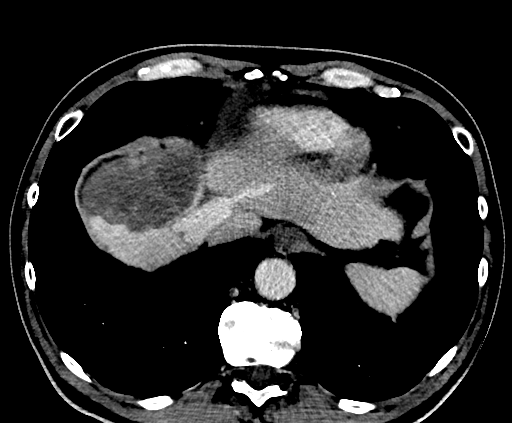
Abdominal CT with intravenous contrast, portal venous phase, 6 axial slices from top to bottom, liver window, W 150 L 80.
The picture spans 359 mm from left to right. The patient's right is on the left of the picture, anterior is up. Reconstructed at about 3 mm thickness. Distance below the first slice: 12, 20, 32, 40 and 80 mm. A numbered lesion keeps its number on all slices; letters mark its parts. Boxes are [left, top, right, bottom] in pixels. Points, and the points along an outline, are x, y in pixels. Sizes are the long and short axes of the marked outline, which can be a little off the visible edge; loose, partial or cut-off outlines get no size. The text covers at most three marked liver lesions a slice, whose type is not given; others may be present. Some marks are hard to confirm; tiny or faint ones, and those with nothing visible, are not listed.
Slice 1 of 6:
(1) This slice shows an oval poorly enhancing, hypoattenuating mass in the liver, about 8.4 x 5.5 cm. Its attenuation is about 50 HU; the adjacent liver is about 95 HU. Its bounding box is [87, 145, 200, 229].
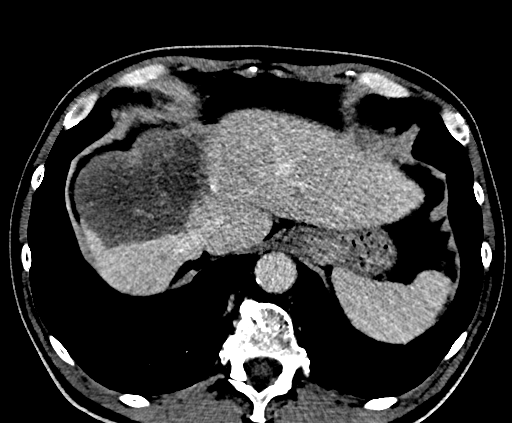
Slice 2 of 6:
(1) A hypoattenuating, poorly enhancing lesion is seen mostly in the right hepatic lobe; it measures about 10.2 x 7.1 cm on this slice. It measures about 45 HU against about 95 HU in the liver around it. Location on the image: [76, 131, 208, 247].
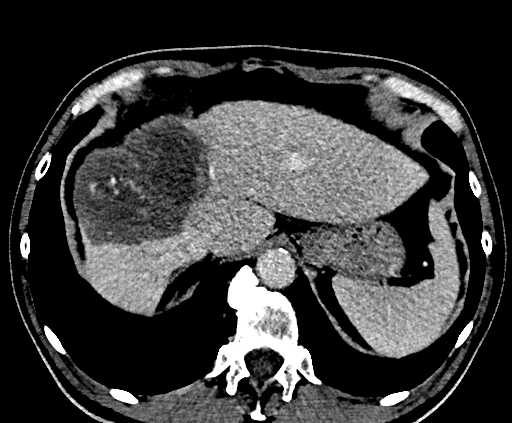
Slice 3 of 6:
(1) An ovoid hypoattenuating, poorly enhancing lesion is seen mostly in the right hepatic lobe; it measures about 10.9 x 7.6 cm on this slice. Its attenuation is about 45 HU; the adjacent liver is about 90 HU. Location on the image: [75, 119, 208, 244].
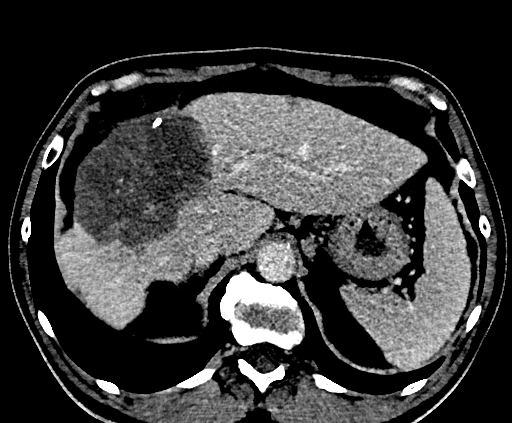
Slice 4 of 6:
Two marked liver lesions are seen on this slice. (1) Ovoid hypoattenuating lesion, 11.0 x 7.8 cm, mainly in the right lobe, subcapsular, within [76, 114, 210, 247]. (2) Hypoattenuating focal lesion, 0.7 cm, in the left hepatic lobe, within [288, 98, 297, 107]. Lesion 2 is too small to characterize. Lesion 1 measures about 40 HU against about 90 HU in the liver around it. It contains markedly hyperattenuating material (over 500 HU) at (154, 124).
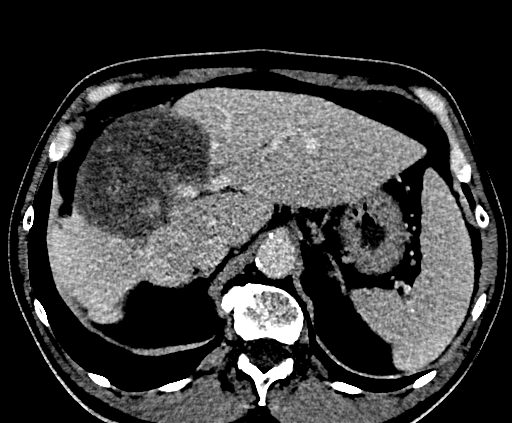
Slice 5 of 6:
(1) This slice shows a hypoattenuating, poorly enhancing lesion mostly in the right hepatic lobe, abutting the liver capsule, about 10.5 x 7.9 cm. It measures about 40 HU against about 95 HU in the liver around it. Position: [76, 109, 209, 241].
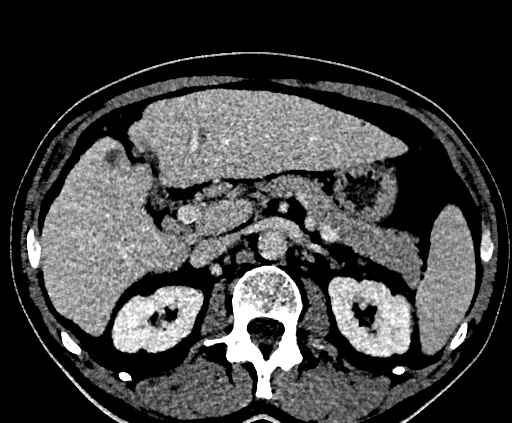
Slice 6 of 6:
(1) This slice shows a rounded hypoattenuating, poorly enhancing lesion in the right liver lobe, toward the front. This slice passes near its lower end. Its attenuation is about 55 HU; the adjacent liver is about 100 HU. Position: (113, 159).
Conclusion: Two marked liver lesions are seen on these slices in both lobes. The largest is 10.8 x 9.8 x 10.4 cm in extent (transverse x anteroposterior x craniocaudal), about 400 mL.